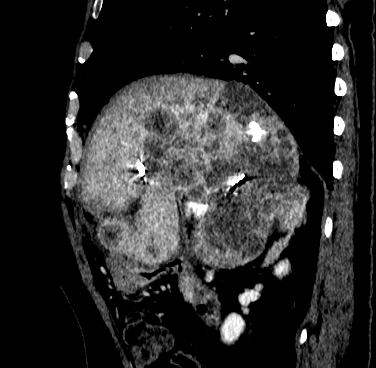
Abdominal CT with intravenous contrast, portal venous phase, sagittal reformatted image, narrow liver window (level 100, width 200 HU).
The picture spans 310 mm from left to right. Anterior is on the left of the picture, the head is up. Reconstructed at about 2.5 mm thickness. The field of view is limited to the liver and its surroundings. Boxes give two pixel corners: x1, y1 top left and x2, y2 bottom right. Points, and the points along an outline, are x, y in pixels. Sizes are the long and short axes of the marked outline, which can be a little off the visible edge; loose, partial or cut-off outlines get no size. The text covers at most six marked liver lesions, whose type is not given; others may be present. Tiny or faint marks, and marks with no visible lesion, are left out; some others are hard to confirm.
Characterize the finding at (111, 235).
Rounded poorly enhancing, hypoattenuating focal lesion in the liver, about 19 x 17 mm. It is hypoattenuating to the liver parenchyma by about 45 HU (60 versus 105 HU).
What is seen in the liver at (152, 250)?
Hypoattenuating lesion in the liver, about 11 x 8 mm. It is hypoattenuating to the liver parenchyma by about 45 HU (70 versus 115 HU).
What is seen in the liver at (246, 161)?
Large hypoattenuating mass in the liver, abutting the liver capsule. It is hypoattenuating to the liver parenchyma by about 25 HU (75 versus 100 HU). Its attenuation is heterogeneous, from about 35 to 130 HU. A markedly hyperattenuating focus of over 1000 HU lies within it at (256, 131).